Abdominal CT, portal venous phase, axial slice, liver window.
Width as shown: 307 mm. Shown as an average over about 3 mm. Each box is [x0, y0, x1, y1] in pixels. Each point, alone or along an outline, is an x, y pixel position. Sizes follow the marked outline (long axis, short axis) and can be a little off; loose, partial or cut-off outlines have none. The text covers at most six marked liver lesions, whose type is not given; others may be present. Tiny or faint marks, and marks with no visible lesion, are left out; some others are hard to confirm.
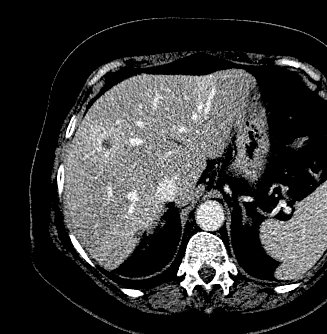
On this image: This slice shows a round poorly enhancing, hypoattenuating lesion in the right liver lobe, about 10 x 10 mm. It measures about 45 HU against about 100 HU in the liver around it. Position: [102, 139, 111, 148].
Conclusion: Round poorly enhancing, hypoattenuating lesion, 1.0 cm, in the right liver lobe.